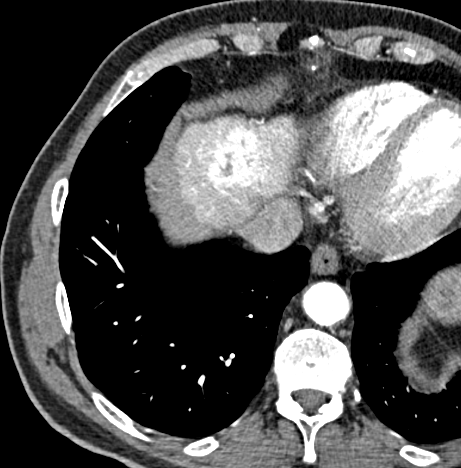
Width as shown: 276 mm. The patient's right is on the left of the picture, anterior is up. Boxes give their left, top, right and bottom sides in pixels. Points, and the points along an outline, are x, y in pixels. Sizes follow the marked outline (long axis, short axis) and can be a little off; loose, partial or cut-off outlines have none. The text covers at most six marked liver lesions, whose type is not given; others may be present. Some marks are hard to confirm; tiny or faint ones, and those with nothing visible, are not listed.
CT of the upper abdomen, transverse slice, soft-tissue window, W 400 L 50.
Hyperattenuating lesion in the liver, about 81 by 67 mm. Its attenuation is about 165 HU; the adjacent liver is about 85 HU. Its attenuation is heterogeneous. Location on the image: left=174, top=119, right=299, bottom=227.